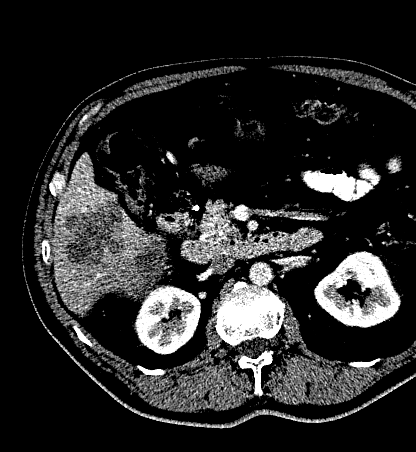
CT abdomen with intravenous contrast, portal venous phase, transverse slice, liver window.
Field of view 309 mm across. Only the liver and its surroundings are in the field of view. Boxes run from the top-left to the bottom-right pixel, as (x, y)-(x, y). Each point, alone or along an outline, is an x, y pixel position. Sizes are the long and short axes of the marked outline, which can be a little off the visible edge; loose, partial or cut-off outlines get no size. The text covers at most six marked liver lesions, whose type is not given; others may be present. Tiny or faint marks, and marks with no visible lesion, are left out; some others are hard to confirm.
{"findings": "One marked liver lesion appears as two separate parts on this slice. (1a) Hypoattenuating, poorly enhancing part, 55 by 48 mm, in the right liver lobe, outline (109, 202) (114, 202) (119, 207) (122, 213) (120, 233) (124, 243) (123, 250) (115, 255) (106, 255) (100, 263) (88, 267) (71, 262) (66, 257) (64, 252) (69, 237) (69, 232) (64, 224) (65, 218) (72, 213) (91, 210) (105, 205). (1b) Poorly enhancing, hypoattenuating part, in the right lobe, at (149, 262).", "appearance": "Part 1a measures about 45 HU against about 80 HU in the liver around it."}